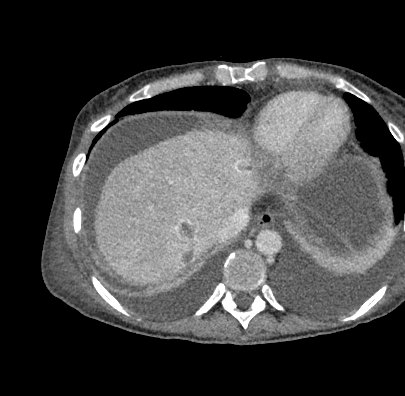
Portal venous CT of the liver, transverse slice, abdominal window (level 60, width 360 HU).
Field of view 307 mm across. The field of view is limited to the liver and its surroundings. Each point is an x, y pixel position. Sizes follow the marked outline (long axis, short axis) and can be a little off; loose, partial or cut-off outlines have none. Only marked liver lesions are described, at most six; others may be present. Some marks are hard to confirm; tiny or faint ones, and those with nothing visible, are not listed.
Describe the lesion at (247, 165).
Hypoattenuating focal lesion in the left hepatic lobe.
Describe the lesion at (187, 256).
Hypoattenuating lesion in the right hepatic lobe, posteriorly, about 0.9 x 0.7 cm.
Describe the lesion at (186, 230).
Poorly enhancing, hypoattenuating lesion in the right lobe, about 1.2 x 1.0 cm. It measures about 55 HU against about 120 HU in the liver around it. Its margin is well defined.